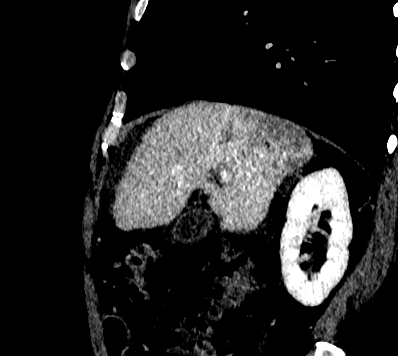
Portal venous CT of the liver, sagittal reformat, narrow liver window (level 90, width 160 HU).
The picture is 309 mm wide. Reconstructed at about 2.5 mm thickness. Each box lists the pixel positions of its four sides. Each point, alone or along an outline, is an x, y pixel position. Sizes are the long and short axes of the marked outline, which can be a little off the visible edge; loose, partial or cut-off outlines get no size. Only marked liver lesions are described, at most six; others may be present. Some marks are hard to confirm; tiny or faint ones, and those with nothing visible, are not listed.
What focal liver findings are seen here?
There is a large hypoattenuating lesion in the right lobe, subcapsular.
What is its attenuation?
It is hypoattenuating to the liver parenchyma by about 20 HU (95 versus 115 HU). It enhances unevenly, from about 65 to 125 HU.
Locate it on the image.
Position: (271, 140).